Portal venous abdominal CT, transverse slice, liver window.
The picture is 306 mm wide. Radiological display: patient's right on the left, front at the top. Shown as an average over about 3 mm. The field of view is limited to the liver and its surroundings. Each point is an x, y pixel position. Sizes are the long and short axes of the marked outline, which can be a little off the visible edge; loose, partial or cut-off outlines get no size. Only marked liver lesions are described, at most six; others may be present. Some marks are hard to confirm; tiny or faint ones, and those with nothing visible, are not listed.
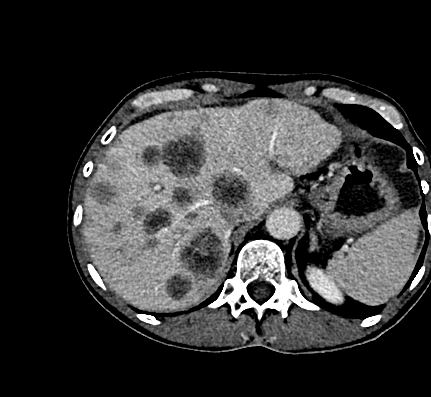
{"findings": "There are at least eight marked areas on this slice; they are parts of at least five liver lesions. (1) Lobulated poorly enhancing, hypoattenuating mass, 56 x 33 mm overall, mostly in the right hepatic lobe, at (203, 257). (2a) Hypoattenuating, poorly enhancing part, 45 x 34 mm, in the liver, at (184, 155). (3) Hypoattenuating, poorly enhancing lesion, 31 x 24 mm, in the liver, at (230, 190). (4a) Lobulated hypoattenuating part in the right hepatic lobe, at (154, 223). It is larger on the slices below. (2b) Hypoattenuating, poorly enhancing part, 17 x 16 mm, in the right hepatic lobe, at (183, 196). (4b) Rounded hypoattenuating part, in the right lobe, at (102, 192). This slice passes near its upper end.", "appearance": "Lesion 1 is hypoattenuating to the liver parenchyma by about 45 HU (45 versus 90 HU). Its outline is notched, as when neighboring lesions touch.", "impression": "Multiple liver lesions. All are hypoattenuating to the liver."}